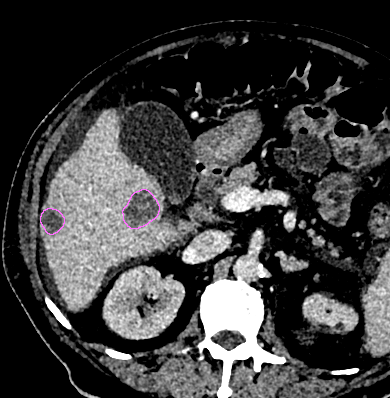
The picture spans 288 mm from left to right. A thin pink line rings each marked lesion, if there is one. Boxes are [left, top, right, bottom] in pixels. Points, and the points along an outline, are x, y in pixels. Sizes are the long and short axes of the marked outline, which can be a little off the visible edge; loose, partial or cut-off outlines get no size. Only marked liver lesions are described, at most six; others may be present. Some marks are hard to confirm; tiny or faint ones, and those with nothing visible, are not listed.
CT of the upper abdomen, axial slice, liver window.
- Findings: This slice shows two marked liver lesions. (1) 3.0 x 2.3 cm hypoattenuating lesion mostly in the right hepatic lobe, at (142, 208). (2) 1.8 x 1.7 cm hypoattenuating lesion in the right hepatic lobe, at (52, 220).
- Appearance: Lesion 1 is hypoattenuating to the liver parenchyma by about 45 HU (40 versus 85 HU).
- Impression: Two liver lesions in the right lobe, the largest 3.0 cm on this slice.